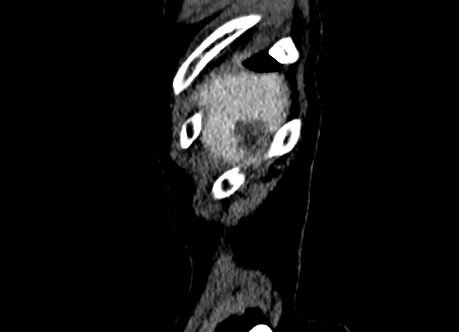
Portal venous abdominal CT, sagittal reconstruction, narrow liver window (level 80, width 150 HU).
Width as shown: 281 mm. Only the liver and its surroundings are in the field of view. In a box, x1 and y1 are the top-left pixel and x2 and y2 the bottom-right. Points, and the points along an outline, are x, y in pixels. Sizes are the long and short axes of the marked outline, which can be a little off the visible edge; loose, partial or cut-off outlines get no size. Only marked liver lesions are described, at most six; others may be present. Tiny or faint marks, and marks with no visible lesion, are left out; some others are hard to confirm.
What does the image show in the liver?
A hypoattenuating, poorly enhancing focal lesion is seen in the right liver lobe.
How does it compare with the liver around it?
It measures about 50 HU against about 100 HU in the liver around it. It may consist of adjoining lesions.
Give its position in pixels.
Position: (253, 130).